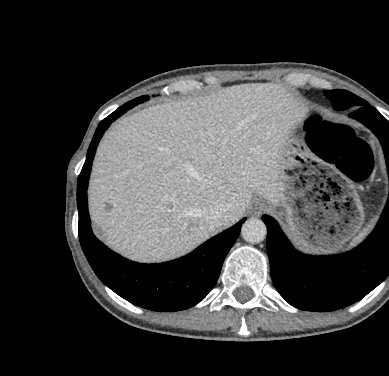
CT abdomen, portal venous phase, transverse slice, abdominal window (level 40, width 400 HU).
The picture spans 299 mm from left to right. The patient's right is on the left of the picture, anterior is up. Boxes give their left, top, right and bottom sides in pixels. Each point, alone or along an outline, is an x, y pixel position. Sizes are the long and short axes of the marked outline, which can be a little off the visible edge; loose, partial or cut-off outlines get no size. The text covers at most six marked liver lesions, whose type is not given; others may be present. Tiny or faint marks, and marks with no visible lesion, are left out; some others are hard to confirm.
{"findings": "At least two marked liver lesions are seen on this slice. (1) Hypoattenuating lesion, 0.7 cm, in the right liver lobe, within left=104, top=203, right=112, bottom=211. (2) Hypoattenuating lesion, in the liver, at (192, 224). It is larger on the slices above. Lesion 1 is too small to characterize.", "impression": "Multiple liver lesions."}